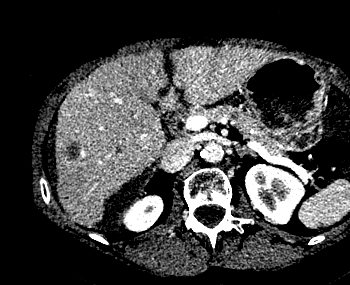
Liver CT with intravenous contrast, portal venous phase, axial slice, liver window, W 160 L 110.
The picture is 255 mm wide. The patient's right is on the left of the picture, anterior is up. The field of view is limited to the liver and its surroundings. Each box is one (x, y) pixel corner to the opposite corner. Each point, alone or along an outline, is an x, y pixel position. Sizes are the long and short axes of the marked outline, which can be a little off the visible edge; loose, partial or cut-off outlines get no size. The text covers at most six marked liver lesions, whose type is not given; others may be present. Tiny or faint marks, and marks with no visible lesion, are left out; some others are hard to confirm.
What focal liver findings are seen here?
This slice shows two marked liver lesions. (1) Rounded hypoattenuating lesion, 14 x 12 mm, in the right lobe, outline 72,142 76,142 79,145 79,156 75,159 70,159 65,154 67,145. (2) 5 mm hypoattenuating lesion in the right lobe, within (116, 147) to (121, 152). At this size, lesion 2 is too small to characterize.
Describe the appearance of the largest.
Lesion 1's attenuation is about 70 HU; the adjacent liver is about 120 HU.